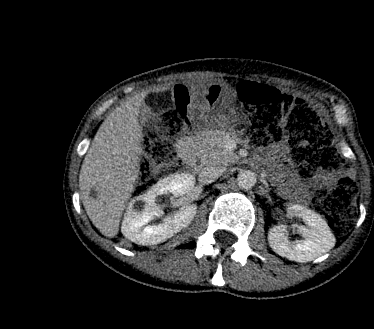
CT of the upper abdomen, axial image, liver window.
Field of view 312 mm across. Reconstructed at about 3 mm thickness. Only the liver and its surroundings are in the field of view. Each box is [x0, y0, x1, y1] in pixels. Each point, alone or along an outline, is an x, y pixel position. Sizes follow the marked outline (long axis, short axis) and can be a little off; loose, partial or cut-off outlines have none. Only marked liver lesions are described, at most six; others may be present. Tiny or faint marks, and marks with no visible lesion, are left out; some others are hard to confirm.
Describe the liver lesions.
Hypoattenuating focal lesion in the right liver lobe, about 0.8 cm.
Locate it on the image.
It lies within [90, 188, 97, 197].